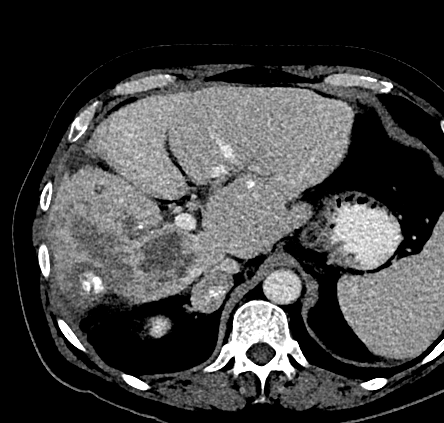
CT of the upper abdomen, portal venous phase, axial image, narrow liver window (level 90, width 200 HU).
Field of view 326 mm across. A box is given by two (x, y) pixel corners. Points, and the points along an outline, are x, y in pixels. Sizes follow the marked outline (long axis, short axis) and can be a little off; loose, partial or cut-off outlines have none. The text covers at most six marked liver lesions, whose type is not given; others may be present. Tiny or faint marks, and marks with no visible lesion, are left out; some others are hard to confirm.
FINDINGS: There is a large hypoattenuating lesion in the right hepatic lobe, abutting the liver capsule. Position: (116, 284).
Impression: Large hypoattenuating lesion in the right hepatic lobe on this slice.